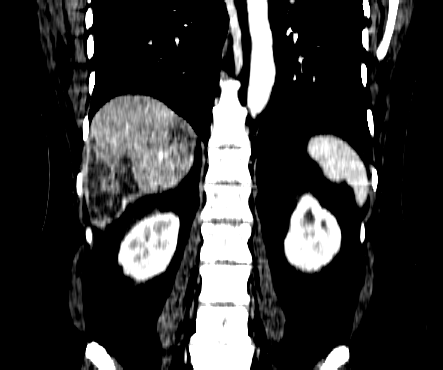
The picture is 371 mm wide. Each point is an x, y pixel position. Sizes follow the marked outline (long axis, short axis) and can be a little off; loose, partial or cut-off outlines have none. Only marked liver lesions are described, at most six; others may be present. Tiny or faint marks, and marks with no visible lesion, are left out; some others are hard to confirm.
Liver CT, coronal reformatted image, narrow liver window (level 80, width 150 HU).
FINDINGS: This plane shows three marked liver lesions. (1) Hypoattenuating mass lesion, 61 x 50 mm, in the right liver lobe, subcapsular, at (107, 185). (2) Hypoattenuating lesion in the liver, subcapsular, at (181, 140). (3) Hypoattenuating lesion, in the right liver lobe, at (93, 140). Only its margin lies in this plane. Lesion 1's attenuation is about 35 HU; the adjacent liver is about 90 HU. Its attenuation is heterogeneous, from about 10 to 80 HU.
Summary: Multiple liver lesions. All are hypoattenuating to the liver.